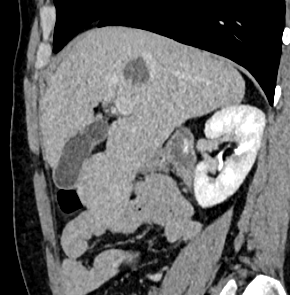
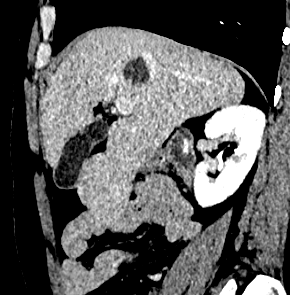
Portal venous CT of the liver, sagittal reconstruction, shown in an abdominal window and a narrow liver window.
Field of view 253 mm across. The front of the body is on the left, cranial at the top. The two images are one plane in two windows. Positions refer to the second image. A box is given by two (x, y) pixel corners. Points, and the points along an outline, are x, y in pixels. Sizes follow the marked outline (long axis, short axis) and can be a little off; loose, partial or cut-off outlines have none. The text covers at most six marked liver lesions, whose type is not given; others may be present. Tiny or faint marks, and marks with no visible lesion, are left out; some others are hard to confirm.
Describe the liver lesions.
Hypoattenuating lesion in the liver, about 2.5 x 2.2 cm.
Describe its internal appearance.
Its attenuation is about 35 HU; the adjacent liver is about 105 HU. It is well defined.
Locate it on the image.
Its outline runs through (138, 57) (142, 59) (147, 69) (148, 76) (144, 83) (140, 85) (134, 85) (125, 77) (124, 68) (129, 61) (137, 59).